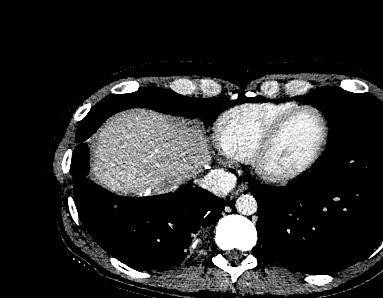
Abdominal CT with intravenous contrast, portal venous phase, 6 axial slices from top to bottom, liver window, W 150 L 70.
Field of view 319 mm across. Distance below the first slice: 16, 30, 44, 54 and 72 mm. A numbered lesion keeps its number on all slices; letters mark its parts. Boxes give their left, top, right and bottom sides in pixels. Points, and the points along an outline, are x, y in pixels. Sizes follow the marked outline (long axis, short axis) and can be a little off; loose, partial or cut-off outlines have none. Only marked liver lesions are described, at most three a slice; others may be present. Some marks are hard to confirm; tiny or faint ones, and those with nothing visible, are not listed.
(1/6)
(1) An ovoid hypoattenuating lesion is seen in the right liver lobe, toward the back. It is larger on the slices below. It measures about 60 HU against about 85 HU in the liver around it. Position: (165, 185).
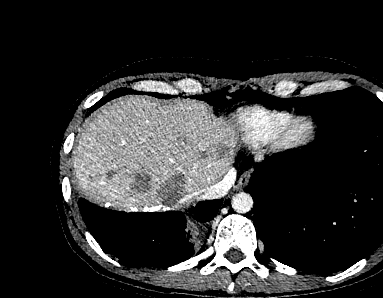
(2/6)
Five marked liver lesions are seen on this slice. (1) 31 by 23 mm oval hypoattenuating, poorly enhancing mass lesion in the right lobe, posteriorly, within left=156, top=173, right=185, bottom=206. (2) Hypoattenuating, poorly enhancing lesion, in the right lobe, posteriorly, at (142, 183). This slice passes near its upper end. (3) Lobulated hypoattenuating focal lesion in the liver, at (221, 151). Lesion 1 measures about 60 HU against about 90 HU in the liver around it.
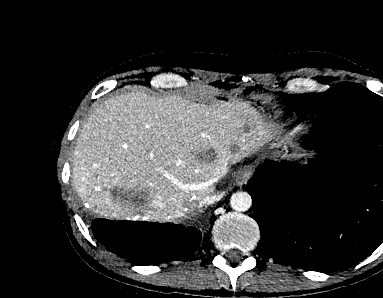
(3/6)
Four focal liver lesions are marked on this slice. (2) Hypoattenuating mass in the right liver lobe, toward the back, at (135, 201). (3) Oval hypoattenuating lesion, 18 by 14 mm, in the liver, within left=195, top=147, right=216, bottom=163. (4) 9 mm hypoattenuating focal lesion in the liver, within left=229, top=144, right=239, bottom=153. At this size, lesion 4 is too small to characterize. Lesion 2's attenuation is about 70 HU; the adjacent liver is about 95 HU.
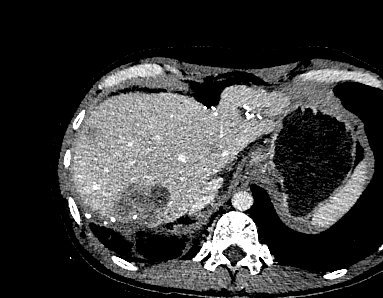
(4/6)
At least two marked liver lesions are seen on this slice. (2) 47 by 34 mm hypoattenuating, poorly enhancing lesion in the right lobe, posteriorly, within left=115, top=184, right=169, bottom=223. (5) Round hypoattenuating focal lesion, 10 by 9 mm, in the right hepatic lobe, within left=87, top=127, right=96, bottom=137. Lesion 2 measures about 60 HU against about 90 HU in the liver around it.
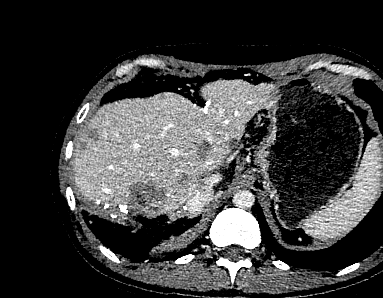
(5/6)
This slice shows five marked liver lesions. (2) 36 by 27 mm hypoattenuating lesion in the right hepatic lobe, toward the back, within left=125, top=182, right=165, bottom=213. (6) Hypoattenuating focal lesion, 15 by 12 mm, in the liver, within left=197, top=141, right=211, bottom=158. (5) 11 by 9 mm hypoattenuating focal lesion in the right hepatic lobe, within left=87, top=128, right=98, bottom=140. Lesion 2 measures about 60 HU against about 90 HU in the liver around it.
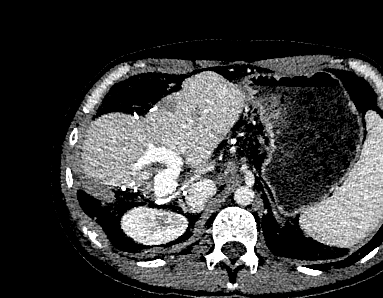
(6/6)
(7) There is a round hypoattenuating lesion in the liver, measuring about 12 by 12 mm. Its attenuation is about 70 HU; the adjacent liver is about 95 HU. Its bounding box is left=162, top=98, right=175, bottom=111.
Conclusion: More than 15 liver lesions are marked in the scan in both lobes.